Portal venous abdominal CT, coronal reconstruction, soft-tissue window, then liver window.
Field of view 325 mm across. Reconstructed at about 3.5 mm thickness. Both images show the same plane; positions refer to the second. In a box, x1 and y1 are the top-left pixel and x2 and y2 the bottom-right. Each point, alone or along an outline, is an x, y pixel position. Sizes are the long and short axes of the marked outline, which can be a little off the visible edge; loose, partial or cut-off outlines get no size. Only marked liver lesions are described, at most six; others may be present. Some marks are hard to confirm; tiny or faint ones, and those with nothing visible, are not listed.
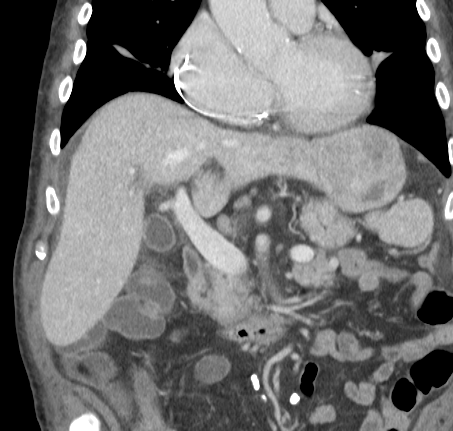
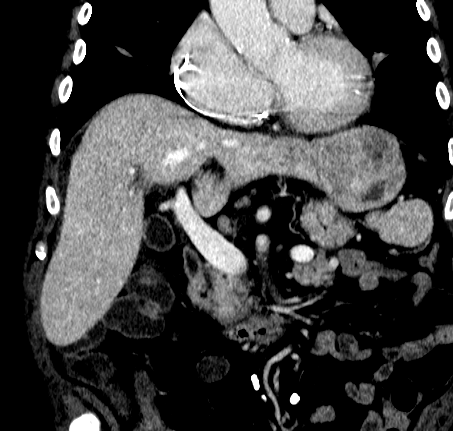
On this image: A hypoattenuating mass is seen in the left hepatic lobe, subcapsular; it measures about 66 by 62 mm on this plane. It measures about 100 HU against about 120 HU in the liver around it. It enhances unevenly, from about 65 to 120 HU. Location on the image: x1=323 y1=127 x2=405 y2=205.
Impression: Hypoattenuating mass in the left hepatic lobe, 6.6 cm on this plane.